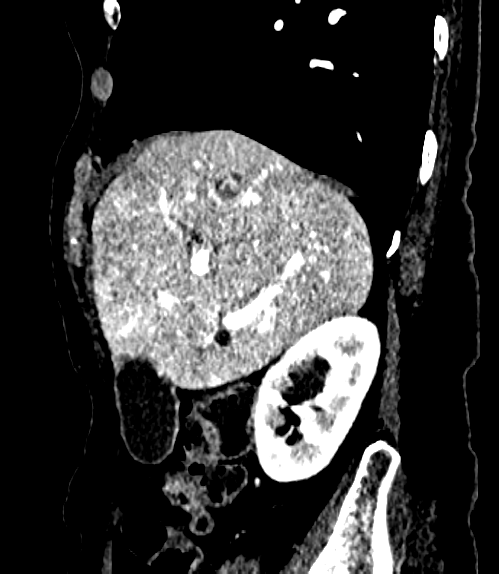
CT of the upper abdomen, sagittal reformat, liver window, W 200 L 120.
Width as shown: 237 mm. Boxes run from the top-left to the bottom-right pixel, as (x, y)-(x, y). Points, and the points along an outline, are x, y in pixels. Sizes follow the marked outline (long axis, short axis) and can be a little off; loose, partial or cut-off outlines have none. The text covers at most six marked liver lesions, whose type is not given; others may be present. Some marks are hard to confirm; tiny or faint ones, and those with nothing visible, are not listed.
This plane shows two marked liver lesions. (1) Hypoattenuating lesion, 1.4 x 1.1 cm, in the right hepatic lobe, within (216, 174)-(239, 199). (2) 0.9 x 0.7 cm hypoattenuating lesion in the right liver lobe, within (215, 328)-(229, 346). Lesion 2 is too small to characterize. Lesion 1's attenuation is about 125 HU; the adjacent liver is about 150 HU.